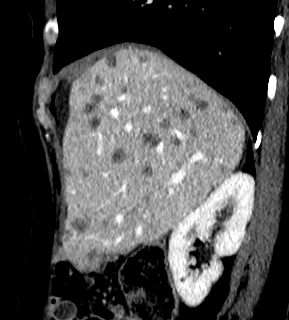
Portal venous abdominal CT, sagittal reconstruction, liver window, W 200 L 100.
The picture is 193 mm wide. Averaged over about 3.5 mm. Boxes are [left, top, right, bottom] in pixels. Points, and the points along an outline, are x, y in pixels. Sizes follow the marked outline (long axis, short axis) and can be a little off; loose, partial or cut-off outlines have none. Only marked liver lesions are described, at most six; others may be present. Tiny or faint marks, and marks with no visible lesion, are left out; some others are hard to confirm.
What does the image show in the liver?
This plane shows at least 12 marked areas, which belong to at least 11 liver lesions. (1a) Hypoattenuating part, 16 by 7 mm, in the liver, within [83, 96, 100, 114]. (2) Ovoid hypoattenuating lesion, 12 by 8 mm, in the liver, within [72, 219, 88, 231]. (3) 10 by 9 mm rounded hypoattenuating lesion in the right lobe, within [144, 133, 158, 146]. (4) Hypoattenuating lesion, 10 by 8 mm, in the right lobe, within [106, 54, 116, 66]. (5) 9 mm hypoattenuating lesion in the right lobe, within [113, 150, 124, 161]. (6) Hypoattenuating lesion, 12 by 7 mm, in the right hepatic lobe, posteriorly, within [191, 97, 207, 108].
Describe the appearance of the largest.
Part 1a's attenuation is about 70 HU; the adjacent liver is about 125 HU.